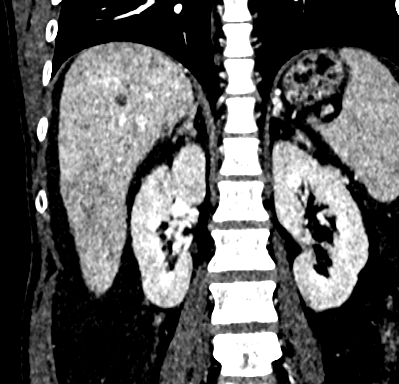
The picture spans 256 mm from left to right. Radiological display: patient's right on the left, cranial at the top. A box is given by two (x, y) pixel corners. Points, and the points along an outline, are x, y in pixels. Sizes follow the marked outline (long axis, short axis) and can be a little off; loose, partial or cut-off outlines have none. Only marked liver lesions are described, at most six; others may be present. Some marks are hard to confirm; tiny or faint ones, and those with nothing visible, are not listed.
Abdominal CT with intravenous contrast, portal venous phase, coronal reformat, liver window, W 150 L 100.
Two focal liver lesions are marked on this plane. (1) 8 mm hypoattenuating focal lesion in the right lobe, within (115, 95)-(126, 106). (2) Hypoattenuating lesion, in the right liver lobe, at (164, 128). At this size, lesion 1 is too small to characterize.